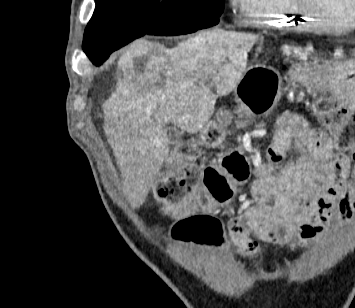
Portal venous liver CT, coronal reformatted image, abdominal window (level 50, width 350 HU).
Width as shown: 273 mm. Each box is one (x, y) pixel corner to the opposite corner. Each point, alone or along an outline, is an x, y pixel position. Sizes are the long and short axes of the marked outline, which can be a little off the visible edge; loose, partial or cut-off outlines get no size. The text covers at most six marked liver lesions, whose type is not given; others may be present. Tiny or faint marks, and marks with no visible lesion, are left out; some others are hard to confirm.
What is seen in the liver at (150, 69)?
Hypoattenuating mass lesion in the liver. It is hypoattenuating to the liver parenchyma by about 25 HU (70 versus 95 HU). It is partially enhancing, ranging from about 25 to 110 HU.
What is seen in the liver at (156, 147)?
Hyperattenuating lesion in the liver. This plane passes near its edge. It is hyperattenuating to the liver parenchyma by about 20 HU (100 versus 80 HU).
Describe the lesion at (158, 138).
Hyperattenuating focal lesion in the liver. Only its margin lies in this plane.